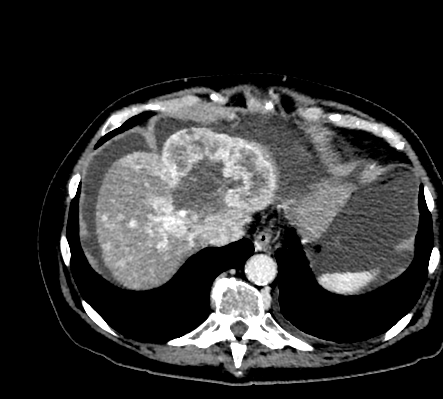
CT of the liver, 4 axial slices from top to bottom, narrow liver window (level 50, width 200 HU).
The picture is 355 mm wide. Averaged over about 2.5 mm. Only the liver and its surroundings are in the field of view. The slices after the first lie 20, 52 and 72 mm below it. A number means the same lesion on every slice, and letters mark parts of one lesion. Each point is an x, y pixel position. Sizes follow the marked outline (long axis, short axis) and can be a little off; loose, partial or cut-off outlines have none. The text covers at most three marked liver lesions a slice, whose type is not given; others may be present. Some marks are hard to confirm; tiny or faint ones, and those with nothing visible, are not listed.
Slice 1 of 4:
This slice shows two marked areas that join into one lesion outside it. (1a) Large heterogeneous part mostly in the left hepatic lobe, at (212, 173). (1b) Hypoattenuating part in the liver, abutting the liver capsule, at (198, 241). Part 1a is heterogeneous, ranging from about 20 to 120 HU. It could be a cluster of lesions or two adjacent lesions that have merged.
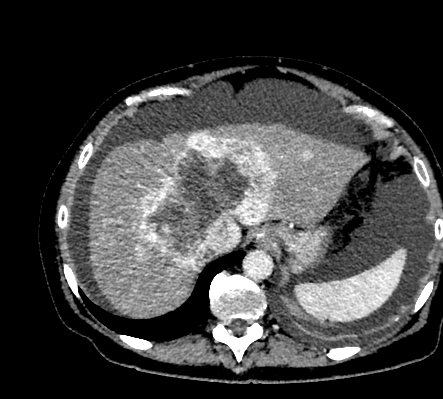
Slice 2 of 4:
Two focal liver lesions are marked on this slice. (1) Large heterogeneous lesion in the liver, at (218, 176). (2) Hyperattenuating lesion, 9 mm, in the left lobe, at (307, 155). Lesion 1's attenuation is heterogeneous, from about 10 to 125 HU.
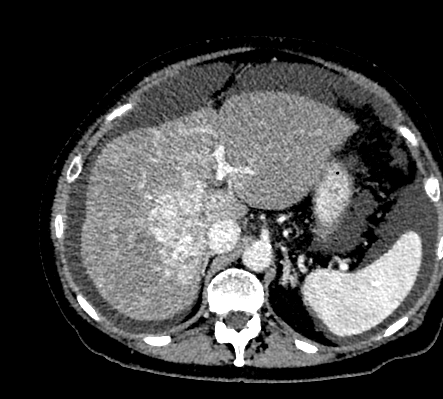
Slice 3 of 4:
(1) Hyperattenuating mass mostly in the right hepatic lobe. This slice passes near its lower end. It is hyperattenuating to the liver parenchyma by about 20 HU (105 versus 85 HU). It is heterogeneous, ranging from about 75 to 135 HU. It lies at (180, 231).
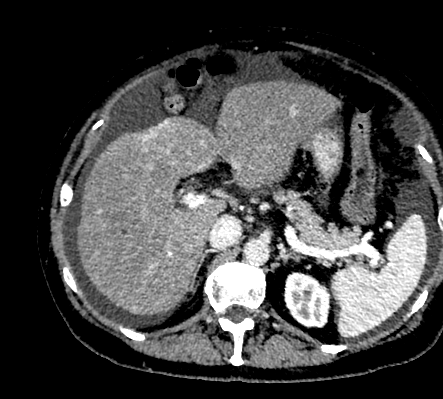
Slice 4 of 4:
(3) A hyperattenuating focal lesion is seen in the left lobe. This slice passes near its upper end. It lies at (293, 111).
Conclusion: These slices show three marked liver lesions.